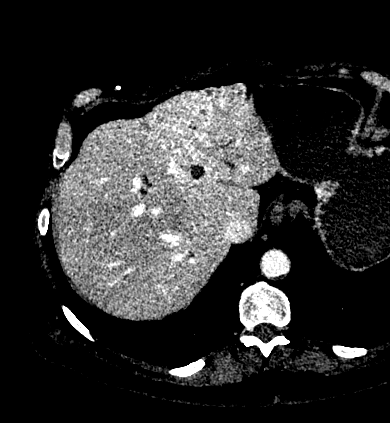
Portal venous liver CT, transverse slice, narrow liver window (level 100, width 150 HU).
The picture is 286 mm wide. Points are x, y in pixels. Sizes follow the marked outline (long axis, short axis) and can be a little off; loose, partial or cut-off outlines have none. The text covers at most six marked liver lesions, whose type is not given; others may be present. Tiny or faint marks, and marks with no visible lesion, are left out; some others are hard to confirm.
This slice shows a hypoattenuating focal lesion in the liver. Its attenuation is about 40 HU; the adjacent liver is about 125 HU. Its margin is well defined. Location on the image: (197, 171).